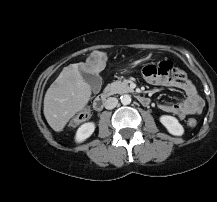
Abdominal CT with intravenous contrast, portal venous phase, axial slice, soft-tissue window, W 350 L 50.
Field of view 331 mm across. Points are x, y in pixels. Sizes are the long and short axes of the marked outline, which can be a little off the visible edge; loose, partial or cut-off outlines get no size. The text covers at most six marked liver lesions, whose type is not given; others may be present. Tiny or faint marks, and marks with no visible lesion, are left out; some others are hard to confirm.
On this image: Ovoid hypoattenuating lesion in the liver, about 3.9 x 2.1 cm. It measures about 65 HU against about 85 HU in the liver around it.
Conclusion: Ovoid hypoattenuating lesion in the liver, up to 3.9 cm here.